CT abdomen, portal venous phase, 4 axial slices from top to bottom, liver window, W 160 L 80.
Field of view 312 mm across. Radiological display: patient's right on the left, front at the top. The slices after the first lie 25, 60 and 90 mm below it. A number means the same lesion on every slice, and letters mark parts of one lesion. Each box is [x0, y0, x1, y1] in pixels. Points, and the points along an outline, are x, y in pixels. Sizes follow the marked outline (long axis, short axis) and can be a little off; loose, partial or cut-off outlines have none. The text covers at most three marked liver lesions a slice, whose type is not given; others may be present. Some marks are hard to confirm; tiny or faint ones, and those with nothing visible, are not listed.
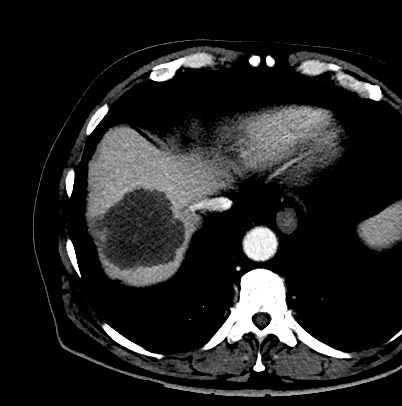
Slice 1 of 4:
(1) A rounded hypoattenuating mass lesion is seen in the right hepatic lobe; it measures about 70 by 62 mm on this slice. Its attenuation is about 25 HU; the adjacent liver is about 90 HU. It is well circumscribed. Its bounding box is [95, 188, 183, 268].
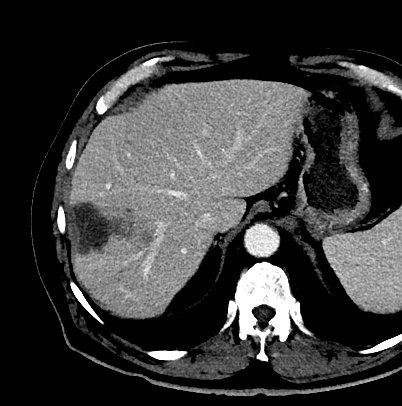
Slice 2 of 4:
(1) This slice shows a hypoattenuating mass lesion in the right hepatic lobe, about 52 by 38 mm overall. It is hypoattenuating to the liver parenchyma by about 55 HU (30 versus 85 HU). It may consist of adjoining lesions. It lies within [69, 203, 132, 253].
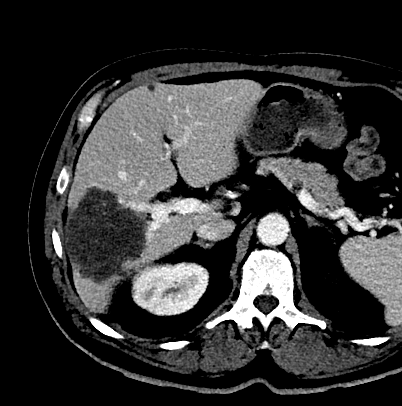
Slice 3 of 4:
Two focal liver lesions are marked on this slice. (1) 74 by 66 mm round hypoattenuating mass lesion in the right lobe, within [62, 187, 146, 282]. (2) 5 mm hypoattenuating lesion in the liver, within [148, 85, 154, 90]. Lesion 2 is too small to characterize. Lesion 1 is hypoattenuating to the liver parenchyma by about 65 HU (25 versus 90 HU). It is well circumscribed.
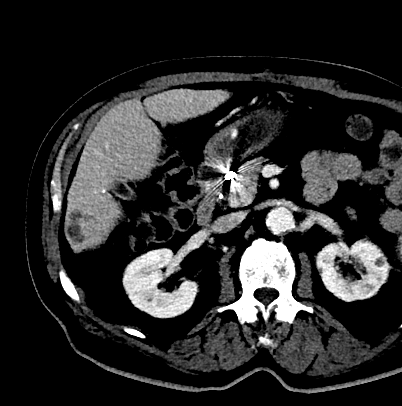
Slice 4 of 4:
(1) There is a lobulated poorly enhancing, hypoattenuating focal lesion in the right hepatic lobe, subcapsular. This slice passes near its lower end. It is hypoattenuating to the liver parenchyma by about 45 HU (45 versus 90 HU). It may consist of adjoining lesions. It lies at (74, 231).
Conclusion: These slices show two marked liver lesions. The largest is 9.6 x 7.5 x 11.2 cm in extent (transverse x anteroposterior x craniocaudal), about 240 mL.